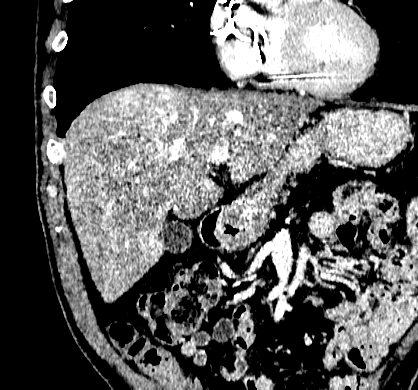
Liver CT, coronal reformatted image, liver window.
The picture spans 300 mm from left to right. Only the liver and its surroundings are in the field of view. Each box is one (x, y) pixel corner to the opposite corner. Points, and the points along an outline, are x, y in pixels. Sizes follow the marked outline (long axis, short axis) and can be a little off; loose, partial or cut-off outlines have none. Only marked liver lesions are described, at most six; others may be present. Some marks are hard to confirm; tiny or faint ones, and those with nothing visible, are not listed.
This plane shows a hyperattenuating focal lesion in the right lobe. Its attenuation is about 85 HU; the adjacent liver is about 55 HU. It lies at (147, 239).